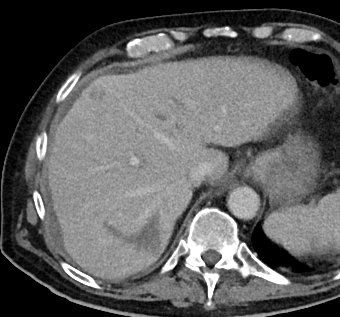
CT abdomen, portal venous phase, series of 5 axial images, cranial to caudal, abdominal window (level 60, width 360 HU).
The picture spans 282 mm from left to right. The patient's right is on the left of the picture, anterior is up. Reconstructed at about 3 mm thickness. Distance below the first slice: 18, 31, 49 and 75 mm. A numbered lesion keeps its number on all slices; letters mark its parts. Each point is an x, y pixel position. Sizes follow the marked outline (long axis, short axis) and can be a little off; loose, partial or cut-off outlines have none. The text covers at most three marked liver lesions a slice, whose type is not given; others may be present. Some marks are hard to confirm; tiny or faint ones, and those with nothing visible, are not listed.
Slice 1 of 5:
Two focal liver lesions are marked on this slice. (1) Hypoattenuating, poorly enhancing mass lesion, in the right liver lobe, posteriorly, at (149, 238). (2) Hypoattenuating lesion, in the right liver lobe, anteriorly, at (94, 94). This slice passes near its upper end. Lesion 1 is hypoattenuating to the liver parenchyma by about 50 HU (45 versus 95 HU).
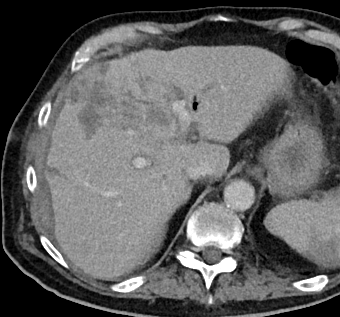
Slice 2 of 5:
Two marked liver lesions are seen on this slice. (2) Large hypoattenuating mass lesion, mainly in the right lobe, at (100, 104). (3) Hypoattenuating, poorly enhancing lesion, in the right liver lobe, at (52, 172). Lesion 2's attenuation is about 65 HU; the adjacent liver is about 90 HU. It could be a cluster of lesions or two adjacent lesions that have merged.
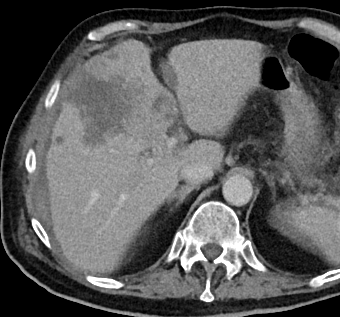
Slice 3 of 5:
This slice shows two marked liver lesions. (2) Large hypoattenuating, poorly enhancing mass mainly in the right lobe, at (109, 105). (4) Hypoattenuating lesion, 8 mm, in the right liver lobe, at (59, 139). Lesion 4 is too small to characterize. Lesion 2 is hypoattenuating to the liver parenchyma by about 45 HU (45 versus 90 HU). It may consist of adjoining lesions.
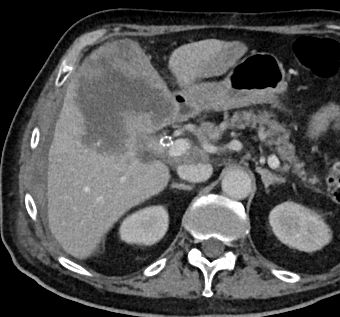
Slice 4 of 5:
(2) Lobulated poorly enhancing, hypoattenuating lesion in the liver, about 103 by 80 mm overall. It is hypoattenuating to the liver parenchyma by about 55 HU (35 versus 90 HU). It may consist of adjoining lesions.
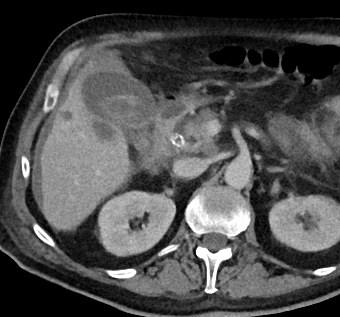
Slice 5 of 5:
This slice shows at least three marked areas, which belong to at least two liver lesions. (2a) Poorly enhancing, hypoattenuating part in the right hepatic lobe, at (106, 129). It is larger on the slices above. (2b) Lobulated poorly enhancing, hypoattenuating part in the liver, at (103, 61). This slice passes near its lower end. (5) 11 by 9 mm hypoattenuating lesion in the right hepatic lobe, at (66, 115). Part 2a's attenuation is about 40 HU; the adjacent liver is about 90 HU.
IMPRESSION: Five marked liver lesions are seen on these slices in the right lobe.